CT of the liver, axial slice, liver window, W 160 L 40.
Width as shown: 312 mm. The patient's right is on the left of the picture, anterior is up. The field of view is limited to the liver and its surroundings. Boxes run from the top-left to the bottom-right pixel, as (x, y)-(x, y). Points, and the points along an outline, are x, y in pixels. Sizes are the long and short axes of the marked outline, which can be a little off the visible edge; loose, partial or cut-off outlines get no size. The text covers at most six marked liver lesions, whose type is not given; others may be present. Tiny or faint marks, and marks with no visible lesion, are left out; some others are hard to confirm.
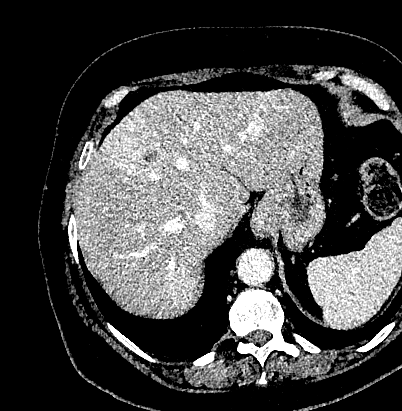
This slice shows a hypoattenuating focal lesion in the liver. It measures about 50 HU against about 85 HU in the liver around it. Location on the image: (149, 157).